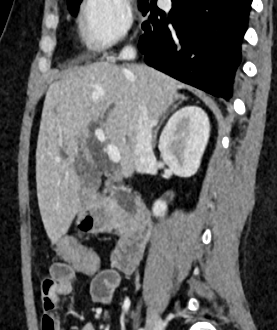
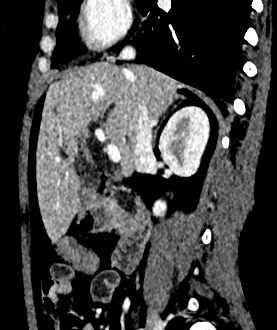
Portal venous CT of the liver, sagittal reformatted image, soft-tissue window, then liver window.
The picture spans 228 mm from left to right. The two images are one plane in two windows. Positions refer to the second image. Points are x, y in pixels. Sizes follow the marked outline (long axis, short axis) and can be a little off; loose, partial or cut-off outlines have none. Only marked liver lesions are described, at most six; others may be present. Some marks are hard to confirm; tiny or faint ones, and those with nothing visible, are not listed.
This plane shows a hypoattenuating lesion in the liver. It is hypoattenuating to the liver parenchyma by about 55 HU (35 versus 90 HU). It is partially enhancing, ranging from about 10 to 75 HU. It lies at (86, 167).